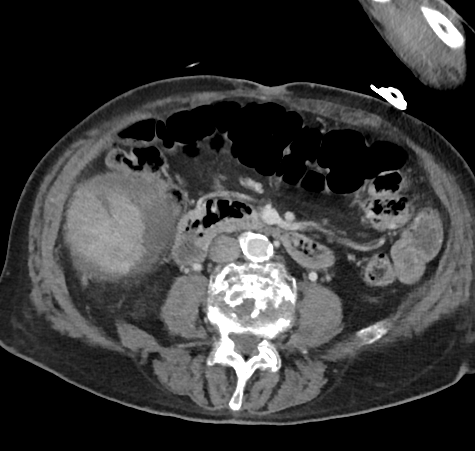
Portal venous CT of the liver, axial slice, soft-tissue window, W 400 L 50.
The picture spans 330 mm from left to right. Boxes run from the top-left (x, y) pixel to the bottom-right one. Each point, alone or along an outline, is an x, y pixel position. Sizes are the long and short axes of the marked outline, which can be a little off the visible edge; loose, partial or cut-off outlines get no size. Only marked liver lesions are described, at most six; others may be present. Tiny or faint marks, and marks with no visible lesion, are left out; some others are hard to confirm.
FINDINGS: There is a large mass lesion in the right liver lobe. It enhances only in part, measuring from about 20 to 100 HU. Position: (118, 220).
Impression: Large mass lesion in the right liver lobe on this slice.